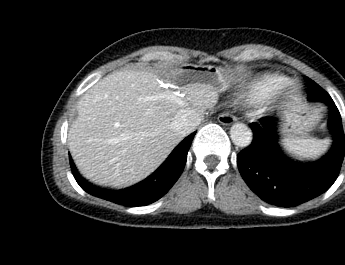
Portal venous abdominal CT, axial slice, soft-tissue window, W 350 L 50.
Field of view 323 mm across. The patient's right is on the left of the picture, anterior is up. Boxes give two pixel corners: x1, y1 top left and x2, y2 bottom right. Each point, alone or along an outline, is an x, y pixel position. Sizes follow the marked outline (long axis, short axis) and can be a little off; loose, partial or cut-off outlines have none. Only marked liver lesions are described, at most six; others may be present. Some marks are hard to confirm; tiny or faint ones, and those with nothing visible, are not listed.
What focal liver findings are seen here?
There is a hypoattenuating lesion in the right hepatic lobe, measuring about 10 x 7 mm.
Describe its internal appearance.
It is hypoattenuating to the liver parenchyma by about 65 HU (65 versus 130 HU).
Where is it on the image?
Its edge follows 74,109 77,111 78,115 75,119 72,119 70,117 72,111.